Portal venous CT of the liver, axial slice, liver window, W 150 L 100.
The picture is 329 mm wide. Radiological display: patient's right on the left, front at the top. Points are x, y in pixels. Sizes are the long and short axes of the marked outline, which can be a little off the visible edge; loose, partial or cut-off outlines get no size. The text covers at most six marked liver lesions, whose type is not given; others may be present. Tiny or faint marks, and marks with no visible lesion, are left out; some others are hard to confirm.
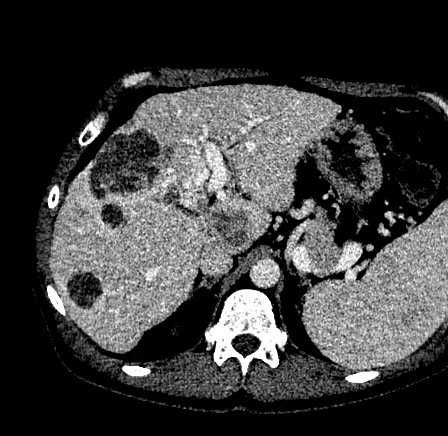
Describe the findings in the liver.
There are four marked areas on this slice; they are parts of two liver lesions. (1a) 6.6 x 4.5 cm ovoid poorly enhancing, hypoattenuating part mostly in the right hepatic lobe, at (127, 163). (1b) Hypoattenuating part in the liver, at (230, 227). (2) 2.7 x 2.4 cm rounded hypoattenuating focal lesion in the right liver lobe, posteriorly, at (84, 288). (1c) 1.8 x 1.5 cm rounded hypoattenuating part in the right hepatic lobe, at (112, 214).
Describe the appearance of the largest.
Part 1a's attenuation is about 55 HU; the adjacent liver is about 115 HU. It is well defined.